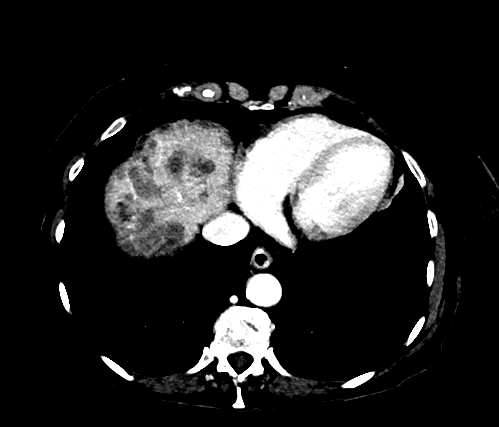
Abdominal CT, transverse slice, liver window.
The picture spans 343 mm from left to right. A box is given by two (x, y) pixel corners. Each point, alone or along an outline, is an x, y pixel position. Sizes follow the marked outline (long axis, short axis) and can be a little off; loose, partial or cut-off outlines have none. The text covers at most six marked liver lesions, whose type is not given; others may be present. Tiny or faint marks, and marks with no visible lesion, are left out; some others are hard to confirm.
This slice shows five marked areas, which belong to two liver lesions. (1a) Lobulated hypoattenuating part, mostly in the right hepatic lobe, at (143, 226). It is larger on the slices below. (1b) Ovoid hypoattenuating part, in the liver, at (180, 163). This slice passes near its upper end. (1c) Lobulated hypoattenuating part in the liver, at (140, 177). It is larger on the slices below. (1d) Hypoattenuating part, in the liver, at (147, 155). This slice passes near its upper end. (2) Hypoattenuating lesion, 0.6 cm, in the liver, within (200, 191)-(207, 199). Lesion 2 is too small to characterize. Part 1a's attenuation is about 85 HU; the adjacent liver is about 135 HU. It is heterogeneous, ranging from about 60 to 120 HU. It may consist of adjoining lesions.